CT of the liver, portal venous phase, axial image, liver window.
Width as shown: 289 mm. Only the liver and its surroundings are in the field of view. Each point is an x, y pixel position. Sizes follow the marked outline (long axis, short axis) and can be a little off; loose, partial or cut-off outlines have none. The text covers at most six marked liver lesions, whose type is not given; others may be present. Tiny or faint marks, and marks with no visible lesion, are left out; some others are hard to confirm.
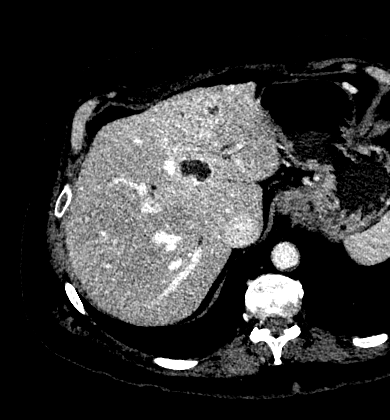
FINDINGS: Two focal liver lesions are marked on this slice. (1) 23 by 13 mm oval hypoattenuating lesion in the liver, at (198, 169). (2) 7 mm hypoattenuating focal lesion in the left lobe, at (213, 110). At this size, lesion 2 is too small to characterize. Lesion 1's attenuation is about 25 HU; the adjacent liver is about 125 HU. It is well circumscribed.
Impression: Multiple liver lesions, up to 2.3 cm here.